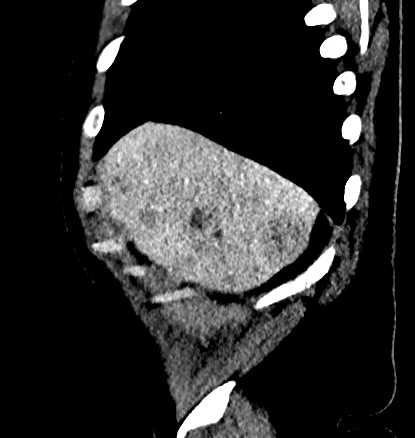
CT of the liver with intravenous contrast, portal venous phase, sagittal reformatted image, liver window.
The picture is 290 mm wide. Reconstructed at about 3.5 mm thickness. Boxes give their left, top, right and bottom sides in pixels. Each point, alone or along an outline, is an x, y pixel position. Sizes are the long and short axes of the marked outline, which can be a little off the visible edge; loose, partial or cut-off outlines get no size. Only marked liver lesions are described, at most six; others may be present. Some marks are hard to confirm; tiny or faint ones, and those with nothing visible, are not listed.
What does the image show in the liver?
This plane shows at least five marked areas, which belong to at least four liver lesions. (1a) Hypoattenuating part, in the right liver lobe, at (207, 224). (2) 36 by 28 mm ovoid hypoattenuating mass lesion in the right hepatic lobe, within left=260, top=213, right=301, bottom=261. (3) 12 by 11 mm round hypoattenuating lesion in the right liver lobe, within left=140, top=210, right=155, bottom=224. (1b) Faintly hypoattenuating part, in the right liver lobe, at (222, 190). (4) 4 mm hypoattenuating focal lesion in the right liver lobe, within left=227, top=277, right=231, bottom=281. At this size, lesion 4 is too small to characterize.
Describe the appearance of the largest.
Part 1a is hypoattenuating to the liver parenchyma by about 20 HU (80 versus 100 HU). It is partially enhancing, ranging from about 35 to 110 HU.